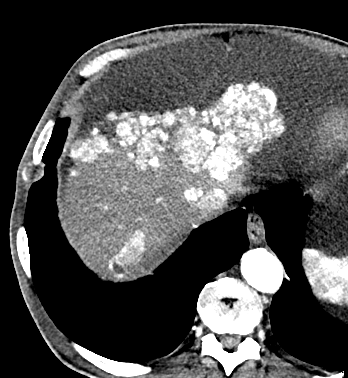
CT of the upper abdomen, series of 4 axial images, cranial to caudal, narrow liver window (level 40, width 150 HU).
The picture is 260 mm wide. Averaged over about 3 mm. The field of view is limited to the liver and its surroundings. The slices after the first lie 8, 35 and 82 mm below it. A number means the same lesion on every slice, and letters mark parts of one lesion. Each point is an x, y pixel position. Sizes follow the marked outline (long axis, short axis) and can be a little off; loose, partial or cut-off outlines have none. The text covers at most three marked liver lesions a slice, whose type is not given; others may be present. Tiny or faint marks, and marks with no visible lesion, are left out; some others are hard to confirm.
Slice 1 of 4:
Three marked liver lesions are seen on this slice. (1) Lobulated hyperattenuating lesion in the liver, 161 x 61 mm overall, at (214, 141). (2) Hyperattenuating lesion, 36 x 17 mm, in the right hepatic lobe, posteriorly, at (127, 256). (3) Hyperattenuating lesion, 11 x 9 mm, in the liver, at (192, 194). Lesion 1 is hyperattenuating to the liver parenchyma by about 50 HU (90 versus 40 HU). Its attenuation is heterogeneous.
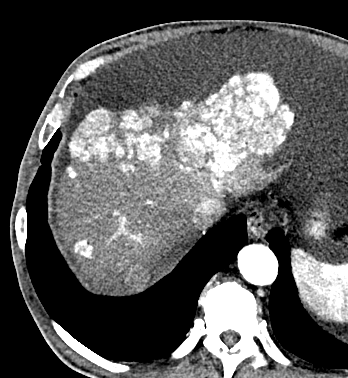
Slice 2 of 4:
This slice shows at least three marked liver lesions. (1) Lobulated hyperattenuating lesion in the liver, 172 x 83 mm overall, at (230, 140). (4) Hyperattenuating focal lesion, 16 x 13 mm, in the right lobe, at (80, 248). (5) Rounded hyperattenuating lesion, 10 x 9 mm, in the right liver lobe, at (70, 173). Lesion 1's attenuation is about 80 HU; the adjacent liver is about 25 HU. Its attenuation is heterogeneous.
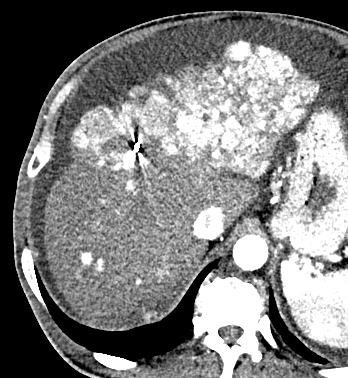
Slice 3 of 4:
Five marked liver lesions are seen on this slice. (1) Lobulated hyperattenuating lesion, 195 x 100 mm overall, in the liver, at (235, 112). (6) 12 x 10 mm hyperattenuating focal lesion in the right liver lobe, posteriorly, at (165, 274). (7) Round hyperattenuating lesion, 11 x 9 mm, in the right lobe, toward the back, at (85, 257). Lesion 1 is hyperattenuating to the liver parenchyma by about 50 HU (80 versus 30 HU). It is heterogeneous.
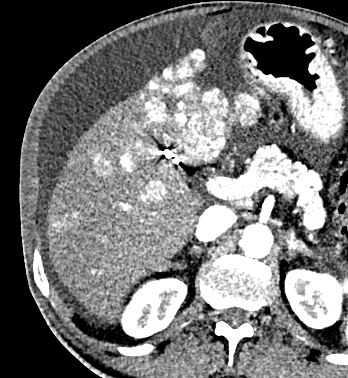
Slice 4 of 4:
Four marked liver lesions are seen on this slice. (1) Large hyperattenuating lesion mostly in the left hepatic lobe, at (185, 112). (8) 18 x 15 mm hyperattenuating lesion in the right liver lobe, at (154, 192). (9) 18 x 12 mm hyperattenuating lesion in the right liver lobe, at (100, 167). Lesion 1 measures about 75 HU against about 25 HU in the liver around it. Its attenuation is heterogeneous.
Impression: The scan holds more than 15 marked liver lesions in both lobes.